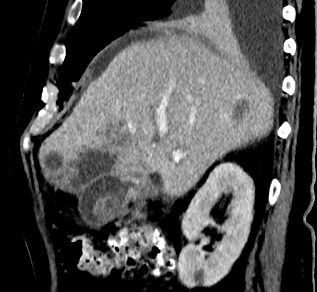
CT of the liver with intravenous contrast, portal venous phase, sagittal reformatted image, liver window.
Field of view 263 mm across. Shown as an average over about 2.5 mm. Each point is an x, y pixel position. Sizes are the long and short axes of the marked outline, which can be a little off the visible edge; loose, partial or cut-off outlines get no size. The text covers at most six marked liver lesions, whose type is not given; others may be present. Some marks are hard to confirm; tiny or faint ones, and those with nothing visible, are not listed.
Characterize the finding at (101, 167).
Large hypoattenuating lesion in the liver.
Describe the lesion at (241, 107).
Ovoid hypoattenuating, poorly enhancing focal lesion in the right liver lobe, toward the back. Only its margin lies in this plane. It measures about 55 HU against about 95 HU in the liver around it.